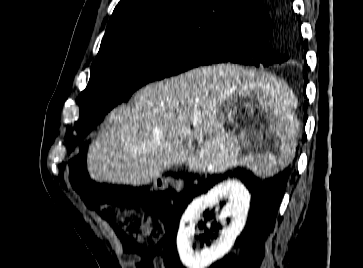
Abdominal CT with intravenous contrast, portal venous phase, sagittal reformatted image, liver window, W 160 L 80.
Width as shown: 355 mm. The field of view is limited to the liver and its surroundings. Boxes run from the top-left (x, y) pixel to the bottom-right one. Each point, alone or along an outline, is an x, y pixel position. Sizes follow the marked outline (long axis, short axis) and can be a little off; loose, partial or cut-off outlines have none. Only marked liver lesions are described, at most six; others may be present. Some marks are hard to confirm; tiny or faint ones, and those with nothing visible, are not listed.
Findings: This plane shows a large hypoattenuating lesion in the right lobe. It is hypoattenuating to the liver parenchyma by about 30 HU (70 versus 100 HU). It is partially enhancing, ranging from about 35 to 105 HU. Location on the image: (251, 127).
IMPRESSION: Large hypoattenuating lesion in the right lobe.